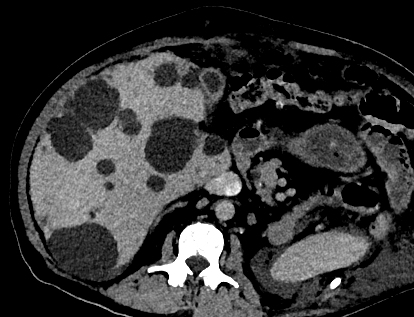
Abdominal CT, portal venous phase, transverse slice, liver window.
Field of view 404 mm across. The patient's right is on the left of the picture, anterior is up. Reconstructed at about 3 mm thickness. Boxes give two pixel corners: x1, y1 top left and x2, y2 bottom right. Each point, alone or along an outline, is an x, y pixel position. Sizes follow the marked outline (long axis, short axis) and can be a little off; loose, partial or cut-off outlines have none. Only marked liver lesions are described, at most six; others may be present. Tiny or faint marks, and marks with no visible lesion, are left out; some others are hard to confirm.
There are nine marked areas on this slice; they are parts of three liver lesions. (1a) Hypoattenuating part, 9.2 x 6.9 cm overall, mainly in the right lobe, outline 94,78 103,79 118,92 119,107 134,112 140,123 140,129 134,135 126,134 115,119 102,128 91,129 89,131 91,148 81,158 69,161 58,154 53,147 47,124 52,119 60,118 63,113 64,99 67,96. (1b) 7.3 x 5.6 cm hypoattenuating part in the right liver lobe, subcapsular, outline 82,223 97,223 103,225 112,235 117,245 118,248 117,267 113,275 105,280 94,280 87,278 81,274 77,274 59,266 52,259 52,252 49,249 49,239 53,231 56,229 76,226. (1c) Round hypoattenuating part, 6.0 x 5.2 cm, in the liver, outline 168,117 182,117 187,121 191,121 196,124 198,131 197,133 198,136 194,143 193,153 187,160 184,166 177,171 161,171 158,170 145,157 145,146 151,137 153,124 159,120 165,119. (1d) Large hypoattenuating part, in the left liver lobe, at (167, 74). (1e) 2.3 x 2.1 cm rounded hypoattenuating part in the left hepatic lobe, subcapsular, outline 209,135 218,135 224,142 223,150 220,153 213,156 208,156 203,152 204,140. (2) Lobulated hypoattenuating lesion in the right hepatic lobe, 3.2 x 1.8 cm overall, outline 104,159 111,160 115,167 114,172 109,177 109,179 114,184 114,186 111,190 107,190 105,188 104,183 106,178 97,171 97,163 100,160. Part 1a is hypoattenuating to the liver parenchyma by about 70 HU (10 versus 80 HU). Its outline is notched, as when neighboring lesions touch. It is well defined.